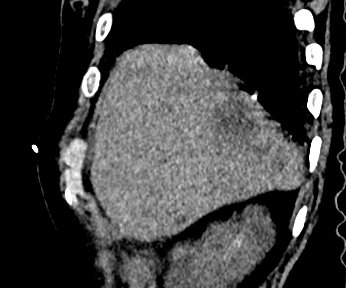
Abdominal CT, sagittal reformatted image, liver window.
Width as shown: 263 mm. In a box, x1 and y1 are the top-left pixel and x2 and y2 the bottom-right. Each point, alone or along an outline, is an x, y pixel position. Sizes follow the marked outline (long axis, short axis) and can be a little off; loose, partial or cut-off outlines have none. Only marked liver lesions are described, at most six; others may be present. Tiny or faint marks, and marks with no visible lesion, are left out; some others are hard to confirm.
On this image: This plane shows at least two marked areas that join into one lesion outside it. (1a) Lobulated part in the right lobe, posteriorly, at (235, 123). This plane passes near its edge. (1b) Part in the right liver lobe, posteriorly, at (279, 160). This plane passes near its edge. Part 1a's outline is notched, as when neighboring lesions touch.